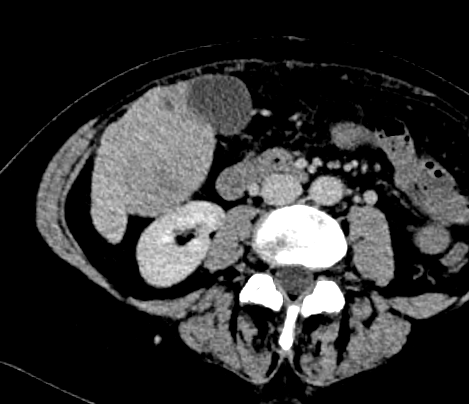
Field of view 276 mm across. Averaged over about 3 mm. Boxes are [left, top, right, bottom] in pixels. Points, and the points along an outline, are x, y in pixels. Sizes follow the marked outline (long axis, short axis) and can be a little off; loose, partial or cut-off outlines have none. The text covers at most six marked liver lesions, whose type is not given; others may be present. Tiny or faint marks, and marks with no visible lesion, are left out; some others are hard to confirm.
Liver CT, axial slice, narrow liver window (level 50, width 200 HU).
On this image: Two focal liver lesions are marked on this slice. (1) Slightly hypoattenuating lesion in the right lobe, at (158, 186). It is larger on the slices above. (2) Hypoattenuating focal lesion, in the right hepatic lobe, anteriorly, at (170, 99). Lesion 1's attenuation is about 60 HU; the adjacent liver is about 75 HU.
Impression: Two liver lesions in the right lobe on this slice.